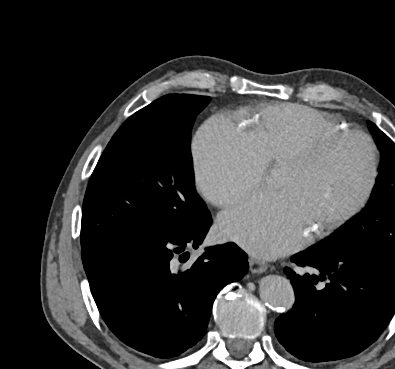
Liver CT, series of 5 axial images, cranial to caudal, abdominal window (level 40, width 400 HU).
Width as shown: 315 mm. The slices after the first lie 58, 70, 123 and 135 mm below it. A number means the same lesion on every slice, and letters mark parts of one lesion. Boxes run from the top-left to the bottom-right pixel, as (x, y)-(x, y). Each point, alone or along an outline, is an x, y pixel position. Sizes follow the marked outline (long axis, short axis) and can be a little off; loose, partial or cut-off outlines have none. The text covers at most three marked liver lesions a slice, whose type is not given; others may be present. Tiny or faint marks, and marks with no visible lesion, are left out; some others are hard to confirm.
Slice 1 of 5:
No marked lesion here.
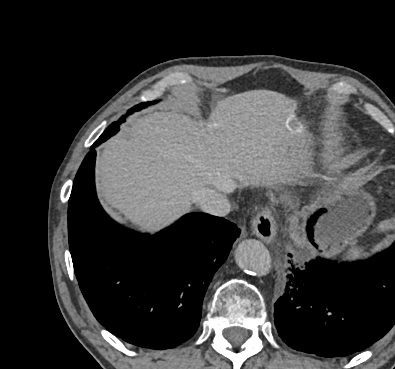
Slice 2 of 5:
(1) This slice shows a mildly hypoattenuating lesion in the left hepatic lobe, about 14 by 11 mm. Its attenuation is about 55 HU; the adjacent liver is about 70 HU. Position: (287, 117)-(300, 131).
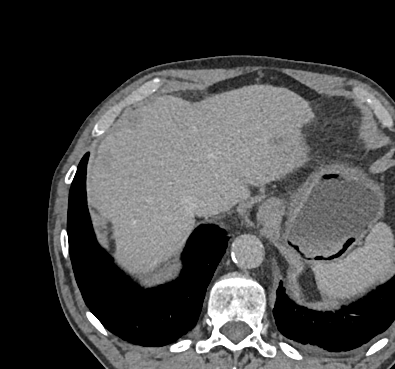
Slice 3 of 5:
Three focal liver lesions are marked on this slice. (2) 13 by 12 mm rounded hypoattenuating lesion in the liver, within (127, 112)-(140, 127). (3) Hypoattenuating focal lesion, 12 by 8 mm, in the left lobe, within (269, 137)-(283, 146). (4) Slightly hypoattenuating focal lesion, 10 by 9 mm, in the right liver lobe, within (100, 154)-(110, 165). Lesion 2 measures about 55 HU against about 75 HU in the liver around it.
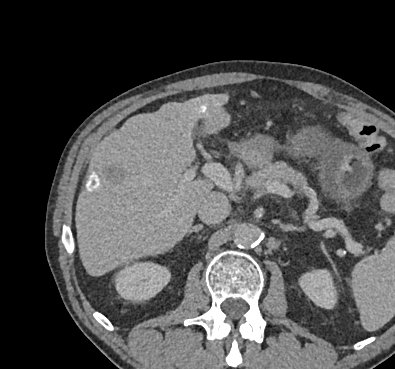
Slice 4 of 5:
Two marked liver lesions are seen on this slice. (5) 20 by 15 mm ovoid hypoattenuating lesion in the right hepatic lobe, within (102, 165)-(126, 183). (6) Hyperattenuating lesion, in the right hepatic lobe, at (92, 183). Lesion 5's attenuation is about 50 HU; the adjacent liver is about 80 HU.
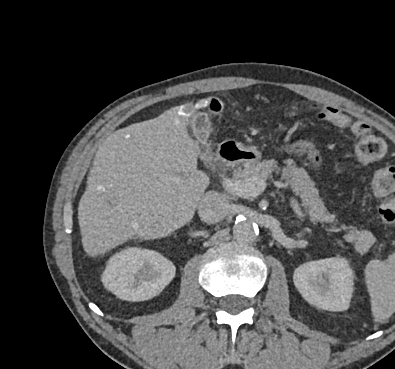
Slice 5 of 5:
(7) This slice shows a hypoattenuating focal lesion in the right lobe, about 4 mm. It is too small to characterize. Location on the image: (108, 200)-(112, 203).
Conclusion: These slices show seven marked liver lesions in both lobes. The largest is 2.0 x 1.6 x 1.7 cm in extent (transverse x anteroposterior x craniocaudal), about 2.6 mL.